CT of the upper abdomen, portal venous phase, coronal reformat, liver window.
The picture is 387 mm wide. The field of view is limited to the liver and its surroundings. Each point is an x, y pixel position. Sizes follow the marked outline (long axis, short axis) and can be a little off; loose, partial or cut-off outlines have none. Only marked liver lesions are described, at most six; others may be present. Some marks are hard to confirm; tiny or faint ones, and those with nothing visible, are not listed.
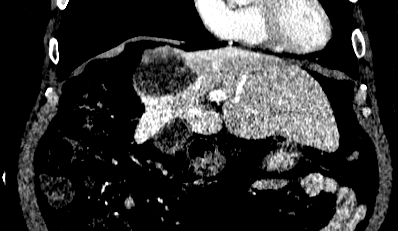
On this image: Two marked liver lesions are seen on this plane. (1) Oval hypoattenuating lesion, 62 by 46 mm, in the liver, subcapsular, at (163, 72). (2) Hypoattenuating lesion, in the left liver lobe, at (233, 125). Lesion 1 measures about 30 HU against about 110 HU in the liver around it. It is partially enhancing, ranging from about 5 to 70 HU.
Summary: Multiple liver lesions, up to 6.2 cm here.